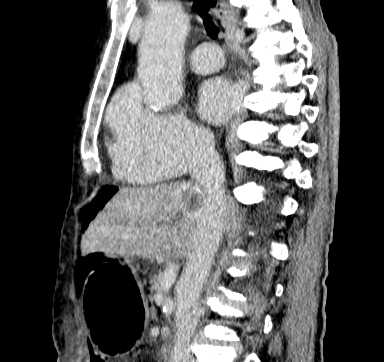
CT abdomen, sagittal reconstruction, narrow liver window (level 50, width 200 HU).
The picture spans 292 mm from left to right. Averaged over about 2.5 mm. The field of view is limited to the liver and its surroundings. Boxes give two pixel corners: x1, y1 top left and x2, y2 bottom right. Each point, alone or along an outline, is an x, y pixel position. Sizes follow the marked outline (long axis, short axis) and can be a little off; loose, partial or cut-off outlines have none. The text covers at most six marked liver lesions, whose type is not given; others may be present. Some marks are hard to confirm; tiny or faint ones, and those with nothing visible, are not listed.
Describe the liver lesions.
There is a hypoattenuating lesion in the liver, measuring about 18 x 14 mm.
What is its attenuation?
Its attenuation is about 50 HU; the adjacent liver is about 80 HU.
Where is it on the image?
Outline: 186,190 196,192 199,196 200,206 196,210 188,210 182,202 182,193.